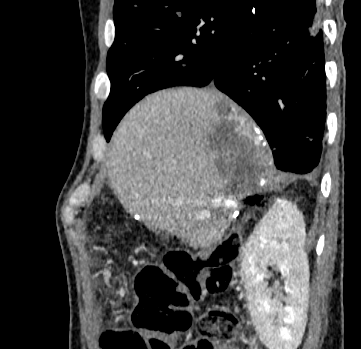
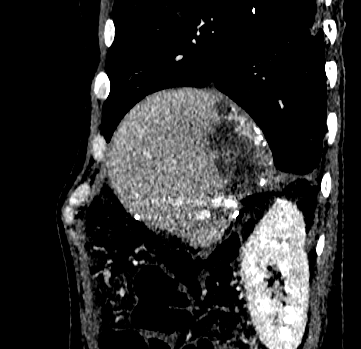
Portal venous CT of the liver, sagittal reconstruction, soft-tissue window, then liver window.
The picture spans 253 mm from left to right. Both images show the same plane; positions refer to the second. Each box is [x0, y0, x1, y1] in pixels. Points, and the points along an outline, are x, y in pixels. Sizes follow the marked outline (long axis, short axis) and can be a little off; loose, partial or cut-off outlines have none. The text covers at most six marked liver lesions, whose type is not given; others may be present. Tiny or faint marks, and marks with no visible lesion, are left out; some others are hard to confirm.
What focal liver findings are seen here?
There is a large lobulated hypoattenuating mass in the right hepatic lobe, abutting the liver capsule.
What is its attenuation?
It measures about 40 HU against about 90 HU in the liver around it. It is partially enhancing, ranging from about 15 to 75 HU. It may consist of adjoining lesions.
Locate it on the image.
Location on the image: (242, 164).